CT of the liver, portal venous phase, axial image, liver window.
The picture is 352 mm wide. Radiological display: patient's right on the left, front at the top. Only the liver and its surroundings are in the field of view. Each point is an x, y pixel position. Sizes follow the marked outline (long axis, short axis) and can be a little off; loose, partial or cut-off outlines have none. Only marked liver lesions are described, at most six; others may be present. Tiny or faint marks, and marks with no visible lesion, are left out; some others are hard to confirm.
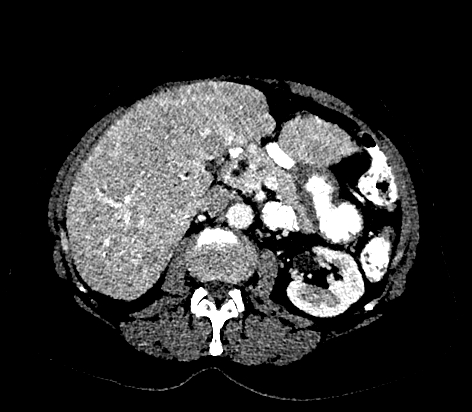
At least two marked liver lesions are seen on this slice. (1) Rounded mildly hypoattenuating lesion, 16 x 15 mm, in the left lobe, at (213, 144). (2) Rounded mildly hypoattenuating lesion, 12 x 11 mm, in the right hepatic lobe, at (150, 258). Lesion 1's attenuation is about 90 HU; the adjacent liver is about 105 HU.